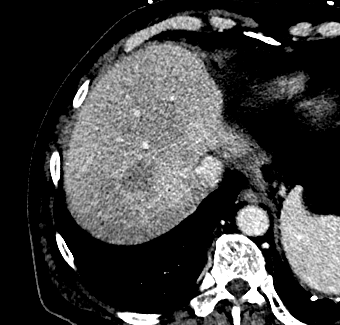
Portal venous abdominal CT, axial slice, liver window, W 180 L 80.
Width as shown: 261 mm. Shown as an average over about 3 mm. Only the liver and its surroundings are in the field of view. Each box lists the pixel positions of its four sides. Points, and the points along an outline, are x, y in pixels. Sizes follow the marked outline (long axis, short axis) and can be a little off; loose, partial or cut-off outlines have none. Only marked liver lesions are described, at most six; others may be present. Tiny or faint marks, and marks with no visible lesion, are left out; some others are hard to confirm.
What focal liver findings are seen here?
Two marked liver lesions are seen on this slice. (1) Hypoattenuating lesion, 2.8 x 2.6 cm, in the right lobe, within left=121, top=162, right=153, bottom=193. (2) Hypoattenuating lesion, in the liver, at (196, 190). This slice passes near its upper end.
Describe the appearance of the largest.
Lesion 1 is hypoattenuating to the liver parenchyma by about 25 HU (75 versus 100 HU).